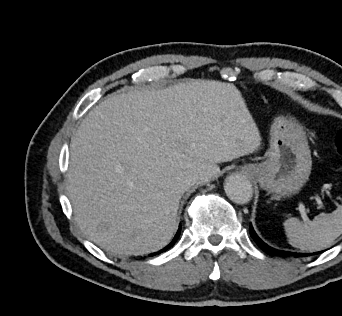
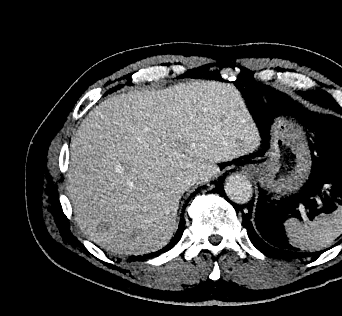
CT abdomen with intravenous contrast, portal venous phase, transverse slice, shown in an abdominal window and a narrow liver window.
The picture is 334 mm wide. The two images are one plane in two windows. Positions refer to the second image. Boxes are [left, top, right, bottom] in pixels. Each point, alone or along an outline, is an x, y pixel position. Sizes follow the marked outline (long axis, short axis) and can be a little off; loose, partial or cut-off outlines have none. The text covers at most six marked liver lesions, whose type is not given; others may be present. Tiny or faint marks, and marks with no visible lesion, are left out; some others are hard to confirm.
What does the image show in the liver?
This slice shows a hypoattenuating lesion in the right hepatic lobe, about 13 by 10 mm.
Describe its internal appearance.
It is hypoattenuating to the liver parenchyma by about 20 HU (65 versus 85 HU).
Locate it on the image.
Outline: 100,222 107,223 109,225 108,229 105,231 98,230 97,226.